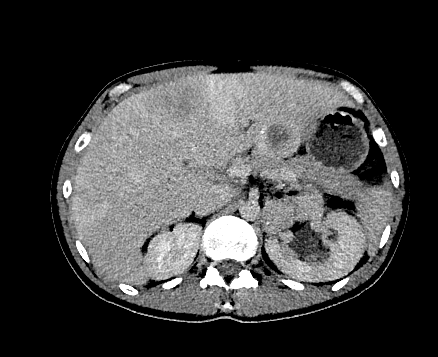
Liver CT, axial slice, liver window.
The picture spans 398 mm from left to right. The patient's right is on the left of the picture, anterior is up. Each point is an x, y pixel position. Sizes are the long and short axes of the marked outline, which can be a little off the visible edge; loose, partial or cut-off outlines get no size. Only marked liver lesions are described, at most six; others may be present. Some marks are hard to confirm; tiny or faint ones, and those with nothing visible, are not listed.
There is a round hypoattenuating focal lesion in the left liver lobe, measuring about 25 x 23 mm. It measures about 50 HU against about 75 HU in the liver around it.